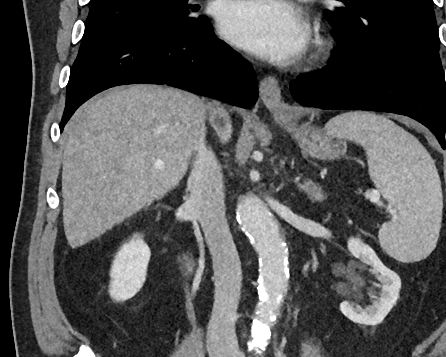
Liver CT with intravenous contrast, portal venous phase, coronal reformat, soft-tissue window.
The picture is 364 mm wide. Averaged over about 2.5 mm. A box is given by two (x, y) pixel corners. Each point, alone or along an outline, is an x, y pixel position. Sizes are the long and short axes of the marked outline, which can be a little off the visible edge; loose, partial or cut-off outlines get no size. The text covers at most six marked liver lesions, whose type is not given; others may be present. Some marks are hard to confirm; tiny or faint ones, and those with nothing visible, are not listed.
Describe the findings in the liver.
This plane shows an oval hypoattenuating lesion in the liver, about 1.0 x 0.7 cm.
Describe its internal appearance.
Its attenuation is about 0 HU; the adjacent liver is about 80 HU.
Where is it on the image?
Location on the image: (214, 118)-(226, 126).